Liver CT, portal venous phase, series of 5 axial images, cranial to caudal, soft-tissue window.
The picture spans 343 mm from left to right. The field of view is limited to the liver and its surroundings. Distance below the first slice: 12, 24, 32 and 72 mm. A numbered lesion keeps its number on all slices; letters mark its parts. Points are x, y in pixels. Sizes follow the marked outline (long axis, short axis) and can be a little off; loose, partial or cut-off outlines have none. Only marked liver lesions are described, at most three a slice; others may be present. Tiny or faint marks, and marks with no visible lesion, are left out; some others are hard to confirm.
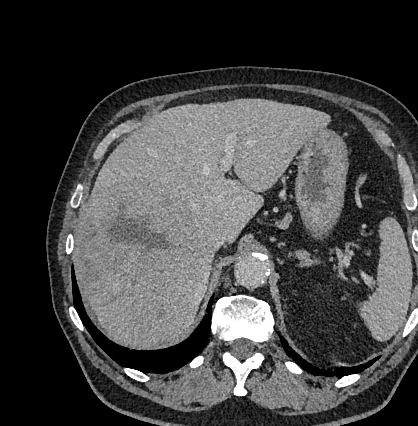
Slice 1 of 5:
(1) Large slightly hypoattenuating lesion mostly in the right hepatic lobe. Its attenuation is about 70 HU; the adjacent liver is about 80 HU. It lies at (144, 262).
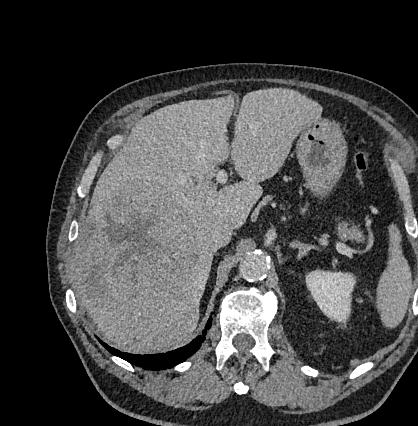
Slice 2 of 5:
(1) This slice shows a faintly hypoattenuating lesion mainly in the right lobe, about 128 x 103 mm. Its attenuation is about 65 HU; the adjacent liver is about 80 HU.
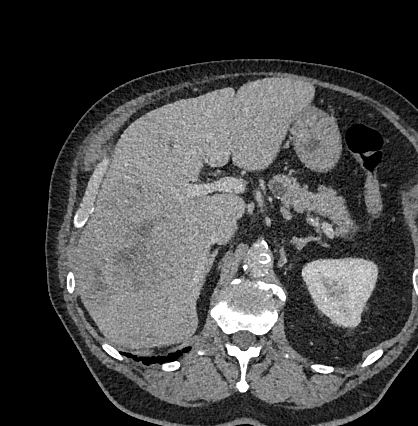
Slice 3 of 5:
Two focal liver lesions are marked on this slice. (1) Large lesion with heterogeneous enhancement, mainly in the right lobe, at (138, 273). (2) 5 mm hypoattenuating lesion in the liver, at (170, 144). At this size, lesion 2 is too small to characterize.
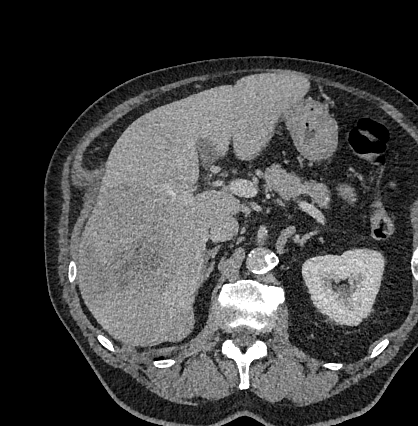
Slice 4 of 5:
(1) There is a large slightly hypoattenuating mass mostly in the right hepatic lobe. It measures about 70 HU against about 80 HU in the liver around it. Position: (137, 255).
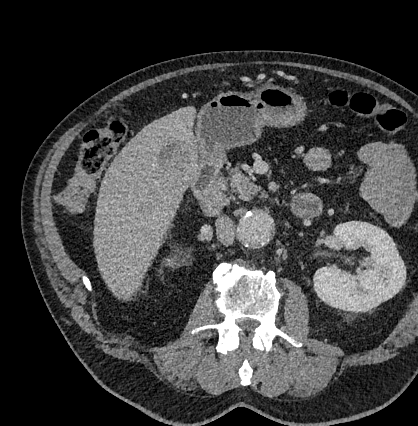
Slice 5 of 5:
(3) There is a round hypoattenuating focal lesion in the liver, measuring about 28 x 26 mm. Its attenuation is about 55 HU; the adjacent liver is about 85 HU.
Summary: These slices show three marked liver lesions.